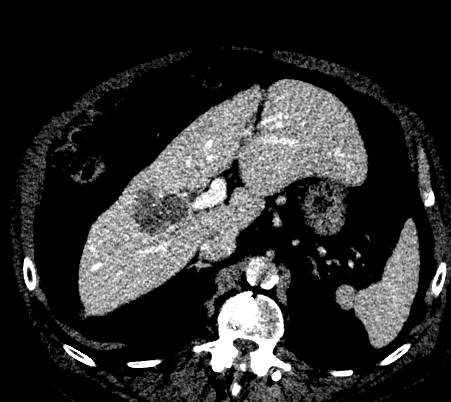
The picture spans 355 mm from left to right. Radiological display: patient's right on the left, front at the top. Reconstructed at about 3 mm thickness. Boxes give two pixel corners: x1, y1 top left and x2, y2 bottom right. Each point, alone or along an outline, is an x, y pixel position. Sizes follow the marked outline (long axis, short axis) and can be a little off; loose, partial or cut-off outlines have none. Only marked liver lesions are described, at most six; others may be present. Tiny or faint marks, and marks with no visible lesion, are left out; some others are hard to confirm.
CT abdomen, portal venous phase, axial slice, liver window, W 160 L 110.
- Findings: There is a hypoattenuating mass lesion in the liver. This slice passes near its lower end.
- Appearance: It measures about 80 HU against about 130 HU in the liver around it.
- Position: It lies at (153, 214).
- Impression: Hypoattenuating mass lesion in the liver.